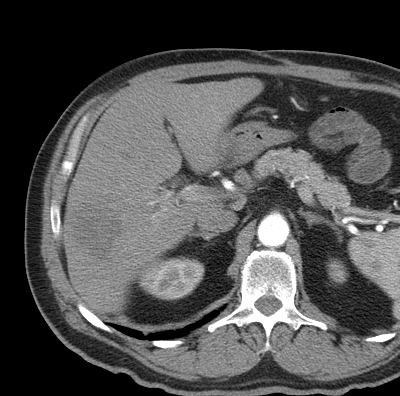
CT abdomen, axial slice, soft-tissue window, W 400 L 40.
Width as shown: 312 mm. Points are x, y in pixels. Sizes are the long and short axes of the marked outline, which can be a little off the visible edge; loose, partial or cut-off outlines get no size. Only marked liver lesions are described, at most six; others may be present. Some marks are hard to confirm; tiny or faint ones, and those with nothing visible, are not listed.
Description: Round hypoattenuating lesion in the right hepatic lobe, about 49 by 43 mm. It measures about 40 HU against about 60 HU in the liver around it.
Conclusion: Round hypoattenuating lesion in the right hepatic lobe, up to 4.9 cm here.